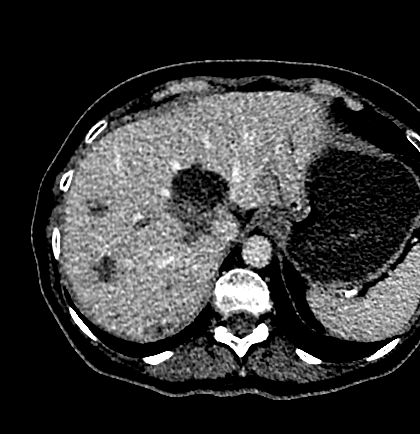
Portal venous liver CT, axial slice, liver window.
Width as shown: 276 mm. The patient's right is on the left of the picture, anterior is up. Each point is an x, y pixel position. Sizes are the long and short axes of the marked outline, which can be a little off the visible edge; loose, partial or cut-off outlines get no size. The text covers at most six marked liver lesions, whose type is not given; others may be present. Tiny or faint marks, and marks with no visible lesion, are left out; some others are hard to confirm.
This slice shows five marked liver lesions. (1) Hypoattenuating mass, 53 x 37 mm, in the liver, at (196, 192). (2) Rounded hypoattenuating, poorly enhancing focal lesion, 19 x 17 mm, in the right lobe, at (106, 270). (3) 16 x 12 mm poorly enhancing, hypoattenuating focal lesion in the right hepatic lobe, at (97, 208). (4) Hypoattenuating focal lesion in the left hepatic lobe, at (268, 174). This slice passes near its upper end. (5) Hypoattenuating focal lesion in the right lobe, posteriorly, at (159, 330). This slice passes near its upper end. Lesion 1's attenuation is about 30 HU; the adjacent liver is about 105 HU. It enhances only in part. It is well circumscribed.